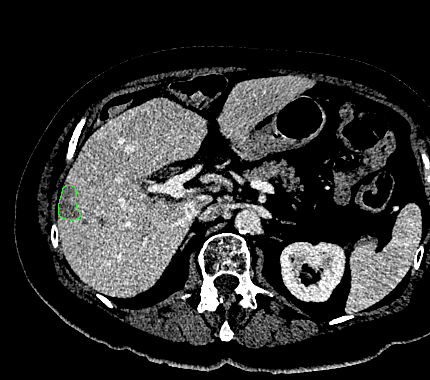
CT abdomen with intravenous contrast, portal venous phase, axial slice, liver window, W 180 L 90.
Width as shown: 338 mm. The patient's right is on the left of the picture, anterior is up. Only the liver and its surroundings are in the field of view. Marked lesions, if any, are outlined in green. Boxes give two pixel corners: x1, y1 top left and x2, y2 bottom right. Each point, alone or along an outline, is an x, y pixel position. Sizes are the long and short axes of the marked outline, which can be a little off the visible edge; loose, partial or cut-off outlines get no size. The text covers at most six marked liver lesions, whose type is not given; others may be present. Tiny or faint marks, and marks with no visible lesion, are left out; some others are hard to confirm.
On this image: Hypoattenuating focal lesion in the right hepatic lobe, subcapsular, about 27 x 15 mm. Its attenuation is about 70 HU; the adjacent liver is about 110 HU.
Summary: Hypoattenuating focal lesion, 2.7 cm, in the right hepatic lobe.